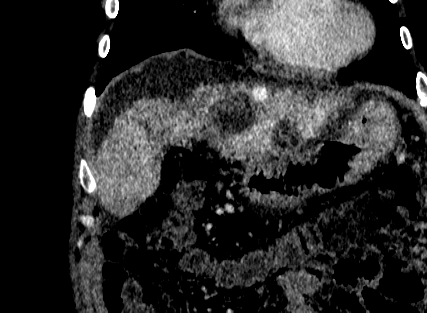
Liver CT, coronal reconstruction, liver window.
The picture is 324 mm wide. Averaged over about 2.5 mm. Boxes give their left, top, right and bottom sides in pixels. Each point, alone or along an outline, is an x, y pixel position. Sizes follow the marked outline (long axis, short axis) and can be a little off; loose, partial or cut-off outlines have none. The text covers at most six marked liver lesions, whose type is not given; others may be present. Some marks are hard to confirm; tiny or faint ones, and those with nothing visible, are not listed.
There are three marked areas on this plane; they are parts of two liver lesions. (1a) Rounded hypoattenuating part, 40 x 34 mm, in the left liver lobe, within left=209, top=90, right=254, bottom=138. (2) Hypoattenuating lesion, 23 x 21 mm, in the left lobe, within left=273, top=120, right=300, bottom=147. (1b) Hyperattenuating part, 11 x 9 mm, in the left hepatic lobe, within left=253, top=87, right=266, bottom=98. Part 1a's attenuation is about 35 HU; the adjacent liver is about 75 HU.